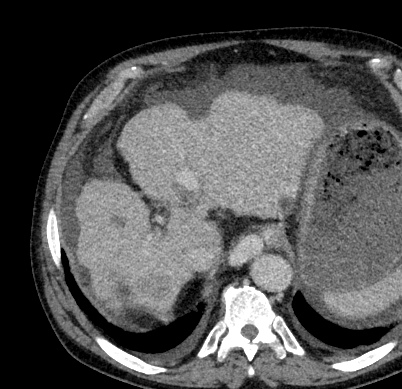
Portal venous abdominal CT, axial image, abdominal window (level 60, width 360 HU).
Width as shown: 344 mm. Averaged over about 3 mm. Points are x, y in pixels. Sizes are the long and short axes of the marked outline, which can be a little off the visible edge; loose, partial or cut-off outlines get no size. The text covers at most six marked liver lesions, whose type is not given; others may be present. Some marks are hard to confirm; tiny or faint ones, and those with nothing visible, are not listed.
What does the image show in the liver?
Three focal liver lesions are marked on this slice. (1) Hypoattenuating mass, 30 x 20 mm, in the liver, at (158, 285). (2) Hypoattenuating, poorly enhancing focal lesion, 14 x 10 mm, in the liver, at (119, 221). (3) 12 x 11 mm round hypoattenuating lesion in the liver, at (284, 203).
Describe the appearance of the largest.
Lesion 1 is hypoattenuating to the liver parenchyma by about 25 HU (75 versus 100 HU).